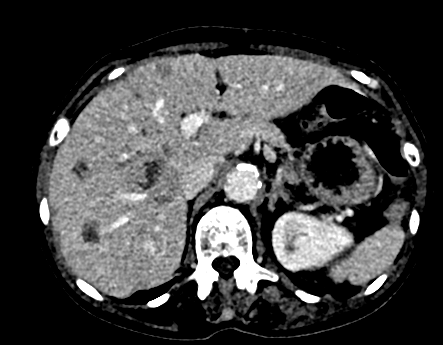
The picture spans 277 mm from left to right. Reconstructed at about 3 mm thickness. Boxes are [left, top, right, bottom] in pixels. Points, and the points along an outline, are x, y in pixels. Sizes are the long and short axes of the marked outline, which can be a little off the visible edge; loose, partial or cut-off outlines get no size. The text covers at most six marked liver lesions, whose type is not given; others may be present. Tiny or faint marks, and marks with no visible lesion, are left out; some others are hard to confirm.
Liver CT, portal venous phase, axial image, liver window.
{"findings": "This slice shows at least four marked liver lesions. (1) Hypoattenuating, poorly enhancing focal lesion mostly in the right hepatic lobe, at (150, 173). (2) Round hypoattenuating, poorly enhancing focal lesion, 1.3 x 1.2 cm, in the right liver lobe, toward the back, within [82, 223, 98, 242]. (3) 1.1 x 1.0 cm rounded poorly enhancing, hypoattenuating focal lesion in the right hepatic lobe, within [72, 161, 88, 177]. (4) 1.0 x 0.8 cm hypoattenuating lesion in the liver, within [156, 63, 171, 76].", "appearance": "Lesion 1 measures about 55 HU against about 95 HU in the liver around it.", "impression": "Multiple liver lesions. All are hypoattenuating to the liver."}